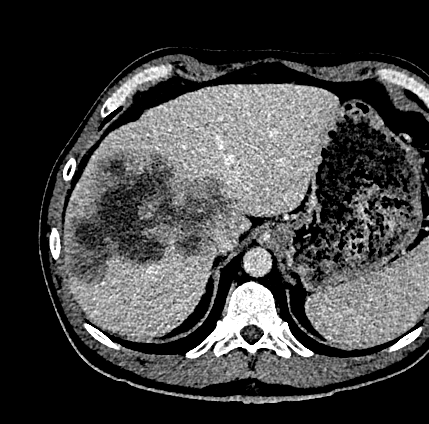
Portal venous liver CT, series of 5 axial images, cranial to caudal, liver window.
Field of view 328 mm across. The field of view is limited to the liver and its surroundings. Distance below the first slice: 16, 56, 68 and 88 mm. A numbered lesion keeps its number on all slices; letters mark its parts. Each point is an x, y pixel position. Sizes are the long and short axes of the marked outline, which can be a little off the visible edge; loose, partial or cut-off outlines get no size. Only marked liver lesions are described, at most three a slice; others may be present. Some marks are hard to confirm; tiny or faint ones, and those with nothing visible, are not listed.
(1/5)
(1) Hypoattenuating mass lesion mostly in the right hepatic lobe, about 14.0 x 8.8 cm overall. It measures about 45 HU against about 90 HU in the liver around it. It enhances only in part, measuring from about 10 to 80 HU.
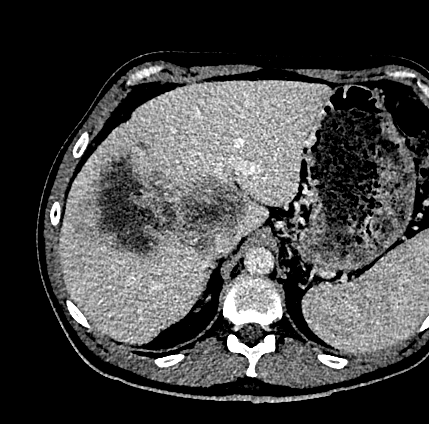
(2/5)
(1) A lobulated hypoattenuating lesion is seen in the liver; it measures about 11.8 x 7.4 cm overall on this slice. Its attenuation is about 50 HU; the adjacent liver is about 90 HU. It is partially enhancing, ranging from about 15 to 80 HU.
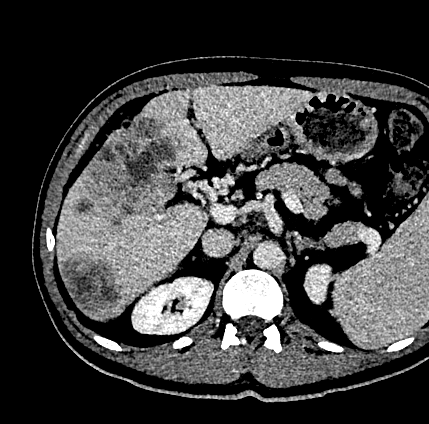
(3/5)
There are four marked areas on this slice; they are parts of two liver lesions. (1a) Hypoattenuating part, 7.8 x 6.6 cm, mainly in the right lobe, at (127, 172). (2) Ovoid poorly enhancing, hypoattenuating mass, 5.3 x 3.9 cm, in the right lobe, toward the back, abutting the liver capsule, at (92, 284). (1b) 1.4 x 1.1 cm hypoattenuating part in the right liver lobe, at (85, 205). Part 1a measures about 60 HU against about 90 HU in the liver around it. It is partially enhancing, ranging from about 25 to 85 HU.
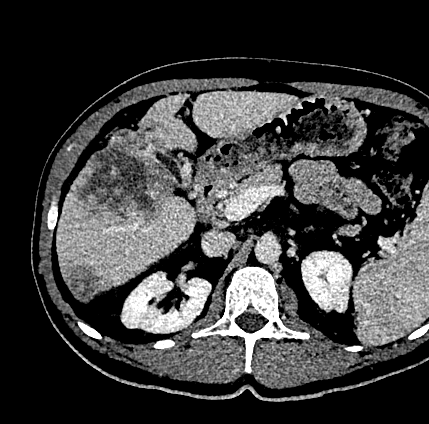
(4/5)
Two marked liver lesions are seen on this slice. (1) Hypoattenuating mass lesion, 7.8 x 6.4 cm, mainly in the right lobe, at (123, 178). (2) Hypoattenuating, poorly enhancing lesion, in the right lobe, posteriorly, subcapsular, at (82, 279). It is larger on the slices above. Lesion 1 is hypoattenuating to the liver parenchyma by about 40 HU (50 versus 90 HU). It enhances only in part, measuring from about 20 to 85 HU.
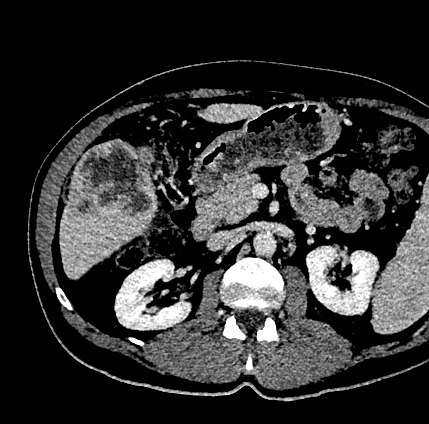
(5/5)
(1) This slice shows a large lobulated hypoattenuating mass in the right hepatic lobe. This slice passes near its lower end. Its attenuation is about 40 HU; the adjacent liver is about 85 HU. It enhances only in part, measuring from about 15 to 80 HU. It lies at (112, 175).
Impression: Marked liver lesions in the right lobe, with areas that join one another between slices. The largest connected area has a longest axial diameter of 145 mm over all slices, spans 167 mm from top to bottom and holds about 650 mL.